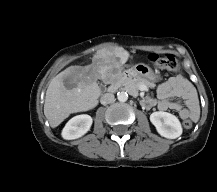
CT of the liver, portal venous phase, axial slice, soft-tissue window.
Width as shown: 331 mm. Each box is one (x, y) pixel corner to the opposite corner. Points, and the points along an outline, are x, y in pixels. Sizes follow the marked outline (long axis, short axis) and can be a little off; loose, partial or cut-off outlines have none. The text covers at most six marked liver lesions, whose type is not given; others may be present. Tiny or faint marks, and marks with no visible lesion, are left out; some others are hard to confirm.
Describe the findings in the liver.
A large lobulated hypoattenuating lesion is seen in the liver.
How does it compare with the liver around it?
Its attenuation is about 75 HU; the adjacent liver is about 105 HU. It enhances unevenly, from about 40 to 105 HU. It may consist of adjoining lesions.
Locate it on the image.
Location on the image: (109, 66).